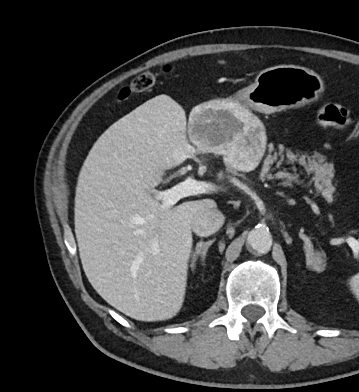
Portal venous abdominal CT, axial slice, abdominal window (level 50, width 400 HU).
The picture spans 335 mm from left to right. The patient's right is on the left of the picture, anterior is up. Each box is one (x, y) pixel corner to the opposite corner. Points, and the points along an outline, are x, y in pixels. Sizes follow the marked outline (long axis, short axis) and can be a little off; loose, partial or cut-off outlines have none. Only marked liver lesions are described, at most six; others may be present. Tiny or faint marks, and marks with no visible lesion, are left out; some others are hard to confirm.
- Findings: This slice shows a hypoattenuating lesion mostly in the left hepatic lobe, subcapsular, about 75 by 40 mm overall.
- Appearance: It measures about 65 HU against about 120 HU in the liver around it. It enhances unevenly, from about 40 to 125 HU. It could be a cluster of lesions or two adjacent lesions that have merged.
- Position: (190, 108) to (264, 167).
- Impression: Hypoattenuating lesion, 7.5 cm, mostly in the left hepatic lobe.